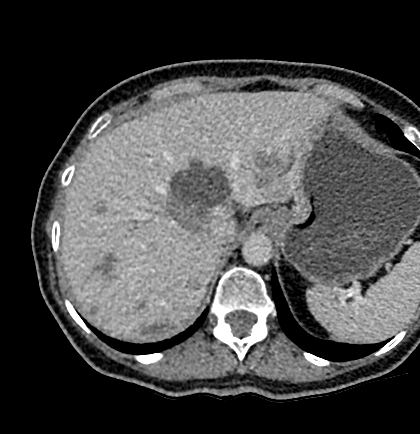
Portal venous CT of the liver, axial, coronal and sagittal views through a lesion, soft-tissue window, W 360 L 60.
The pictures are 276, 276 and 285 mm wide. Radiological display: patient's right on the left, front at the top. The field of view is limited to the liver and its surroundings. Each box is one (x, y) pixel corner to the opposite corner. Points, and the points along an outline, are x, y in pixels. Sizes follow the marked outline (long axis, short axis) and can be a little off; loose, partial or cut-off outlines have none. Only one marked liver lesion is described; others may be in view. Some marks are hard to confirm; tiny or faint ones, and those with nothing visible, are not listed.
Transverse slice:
A hypoattenuating lesion is seen in the liver; it measures about 5.1 x 4.0 cm on this slice. It is hypoattenuating to the liver parenchyma by about 80 HU (25 versus 105 HU). It enhances only in part, measuring from about -5 to 70 HU. It is well defined. Its bounding box is (166, 160) to (230, 237).
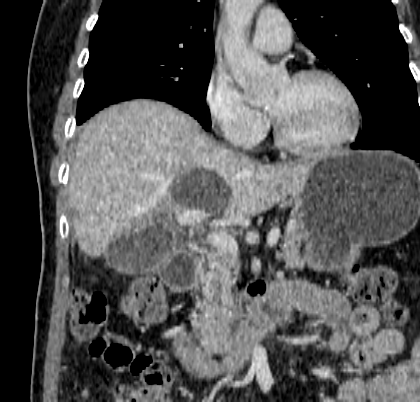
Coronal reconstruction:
4.0 x 3.0 cm. It lies within (170, 168) to (230, 215).
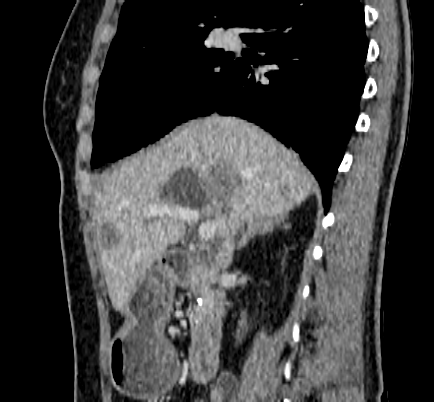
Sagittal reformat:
5.5 x 3.6 cm. It lies within (160, 162) to (241, 215).
IMPRESSION: The lesion is 4.3 x 5.5 x 3.8 cm in extent (transverse x anteroposterior x craniocaudal), about 32 mL.